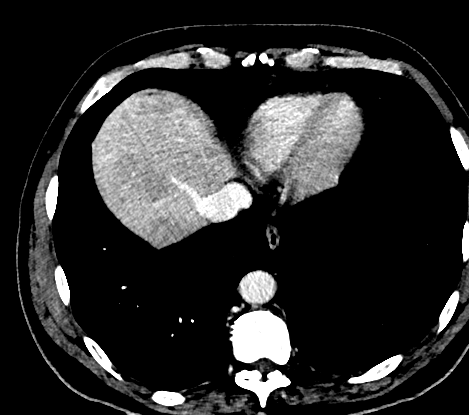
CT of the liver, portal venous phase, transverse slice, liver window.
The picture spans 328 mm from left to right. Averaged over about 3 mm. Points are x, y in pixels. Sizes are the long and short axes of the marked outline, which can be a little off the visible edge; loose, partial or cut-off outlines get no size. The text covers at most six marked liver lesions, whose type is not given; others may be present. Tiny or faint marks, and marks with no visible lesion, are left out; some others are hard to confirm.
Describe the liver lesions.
A mildly hypoattenuating lesion is seen in the liver.
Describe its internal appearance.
It is hypoattenuating to the liver parenchyma by about 15 HU (95 versus 110 HU).
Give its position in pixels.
Position: (154, 183).